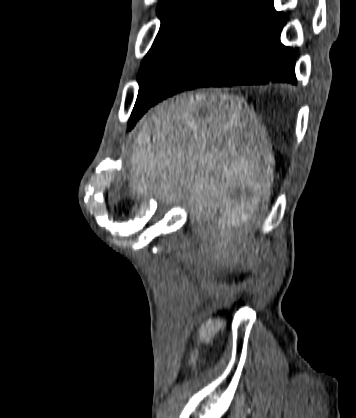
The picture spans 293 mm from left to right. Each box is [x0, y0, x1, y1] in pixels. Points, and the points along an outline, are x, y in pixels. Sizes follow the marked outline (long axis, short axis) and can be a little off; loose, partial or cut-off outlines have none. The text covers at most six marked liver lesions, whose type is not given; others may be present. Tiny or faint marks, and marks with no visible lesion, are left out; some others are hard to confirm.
CT abdomen, portal venous phase, sagittal reformat, narrow liver window (level 80, width 200 HU).
There is a hypoattenuating lesion in the right lobe, measuring about 20 x 12 mm. It is hypoattenuating to the liver parenchyma by about 25 HU (65 versus 90 HU). Location on the image: [229, 185, 252, 201].